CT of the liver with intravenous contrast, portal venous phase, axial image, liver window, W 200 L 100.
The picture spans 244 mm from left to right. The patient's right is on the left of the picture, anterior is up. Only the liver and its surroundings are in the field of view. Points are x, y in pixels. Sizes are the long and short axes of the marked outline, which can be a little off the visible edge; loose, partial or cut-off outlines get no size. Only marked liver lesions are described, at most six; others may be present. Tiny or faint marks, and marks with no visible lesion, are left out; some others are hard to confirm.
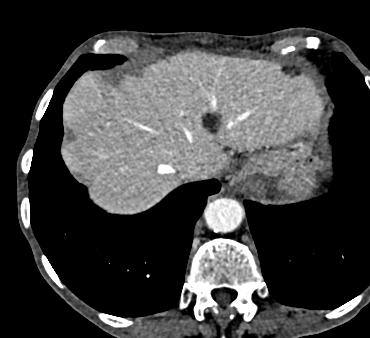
Description: Two marked liver lesions are seen on this slice. (1) 1.4 x 1.3 cm rounded hypoattenuating lesion in the left liver lobe, at (211, 122). (2) Poorly enhancing, hypoattenuating focal lesion, in the left hepatic lobe, at (293, 68). Lesion 1 measures about 35 HU against about 120 HU in the liver around it. It is well circumscribed.
Conclusion: Two liver lesions in the left lobe on this slice.